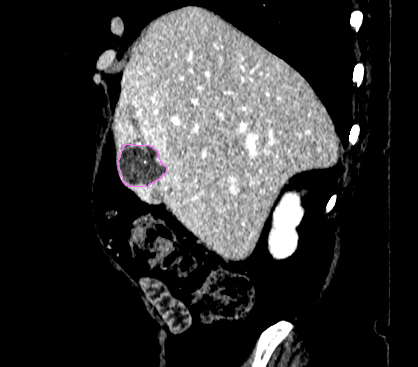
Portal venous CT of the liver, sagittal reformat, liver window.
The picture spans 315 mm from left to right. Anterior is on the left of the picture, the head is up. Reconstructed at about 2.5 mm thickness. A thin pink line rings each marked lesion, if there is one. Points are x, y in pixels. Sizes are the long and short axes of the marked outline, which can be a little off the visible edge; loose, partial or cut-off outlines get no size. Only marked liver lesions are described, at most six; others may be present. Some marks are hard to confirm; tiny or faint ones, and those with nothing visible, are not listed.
{"findings": "There is a round hypoattenuating, poorly enhancing lesion in the right hepatic lobe, toward the front, measuring about 36 x 33 mm.", "appearance": "Its attenuation is about 45 HU; the adjacent liver is about 125 HU. It is well circumscribed.", "impression": "Round hypoattenuating, poorly enhancing lesion in the right hepatic lobe, up to 3.6 cm here."}